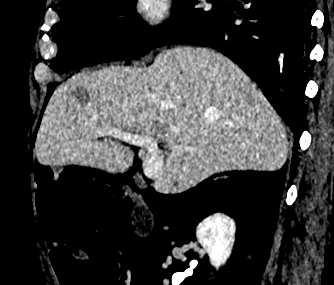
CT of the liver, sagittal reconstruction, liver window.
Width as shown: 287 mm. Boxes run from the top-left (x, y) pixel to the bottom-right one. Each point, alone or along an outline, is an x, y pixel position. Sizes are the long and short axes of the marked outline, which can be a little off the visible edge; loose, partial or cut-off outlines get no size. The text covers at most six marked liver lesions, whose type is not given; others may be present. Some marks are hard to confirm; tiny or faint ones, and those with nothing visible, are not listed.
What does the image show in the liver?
This plane shows a hypoattenuating lesion in the left liver lobe, about 1.8 x 1.4 cm.
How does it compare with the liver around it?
It measures about 75 HU against about 105 HU in the liver around it.
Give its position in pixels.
Its outline runs through 76,86 83,86 86,88 89,99 87,103 84,105 80,105 76,103 72,96 71,92 73,88.